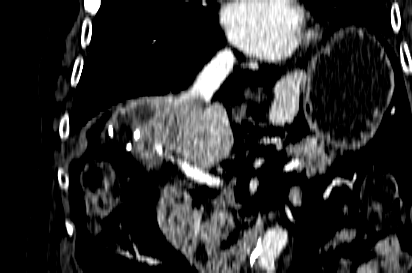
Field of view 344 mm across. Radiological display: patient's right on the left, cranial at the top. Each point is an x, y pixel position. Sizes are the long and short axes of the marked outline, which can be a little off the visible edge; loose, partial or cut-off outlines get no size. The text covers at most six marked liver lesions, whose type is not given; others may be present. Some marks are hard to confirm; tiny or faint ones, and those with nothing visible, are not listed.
CT of the liver, coronal reformat, liver window.
Hypoattenuating lesion in the liver, about 27 x 20 mm. Its attenuation is about 65 HU; the adjacent liver is about 125 HU.